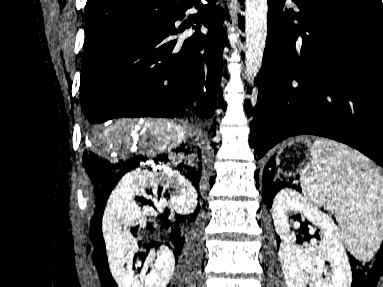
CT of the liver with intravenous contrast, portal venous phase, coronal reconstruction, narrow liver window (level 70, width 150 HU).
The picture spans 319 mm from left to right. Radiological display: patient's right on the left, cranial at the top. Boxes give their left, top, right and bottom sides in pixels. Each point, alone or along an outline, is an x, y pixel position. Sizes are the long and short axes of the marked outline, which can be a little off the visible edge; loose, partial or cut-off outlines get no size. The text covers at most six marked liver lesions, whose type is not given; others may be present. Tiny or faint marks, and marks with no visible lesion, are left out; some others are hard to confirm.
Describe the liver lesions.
A heterogeneous lesion is seen in the right lobe.
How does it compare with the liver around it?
It contains markedly hyperattenuating material (over 500 HU) at (135, 137).
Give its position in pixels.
It lies at (134, 139).